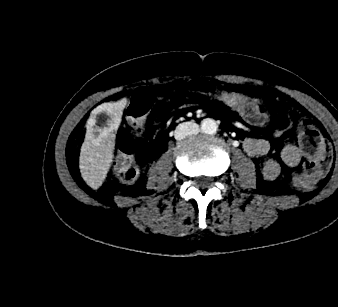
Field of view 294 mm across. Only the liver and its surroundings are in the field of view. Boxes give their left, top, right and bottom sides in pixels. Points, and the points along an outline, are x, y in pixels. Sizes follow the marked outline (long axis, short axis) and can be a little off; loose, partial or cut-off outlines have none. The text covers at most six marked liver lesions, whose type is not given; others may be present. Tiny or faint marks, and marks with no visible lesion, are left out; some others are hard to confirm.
Abdominal CT with intravenous contrast, portal venous phase, axial image, liver window, W 200 L 80.
Findings: Rounded hypoattenuating lesion in the right liver lobe, about 1.4 x 1.2 cm. Its attenuation is about 25 HU; the adjacent liver is about 110 HU. It is well circumscribed. Its outline runs through (100, 113) (105, 113) (109, 117) (107, 124) (103, 127) (98, 127) (96, 125) (96, 116).
Summary: Rounded hypoattenuating lesion in the right liver lobe, up to 1.4 cm here.